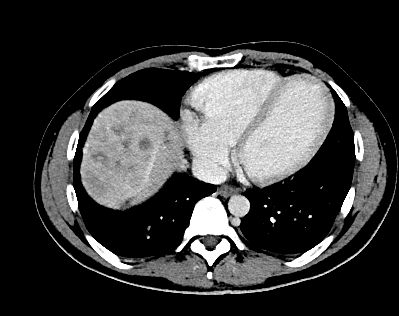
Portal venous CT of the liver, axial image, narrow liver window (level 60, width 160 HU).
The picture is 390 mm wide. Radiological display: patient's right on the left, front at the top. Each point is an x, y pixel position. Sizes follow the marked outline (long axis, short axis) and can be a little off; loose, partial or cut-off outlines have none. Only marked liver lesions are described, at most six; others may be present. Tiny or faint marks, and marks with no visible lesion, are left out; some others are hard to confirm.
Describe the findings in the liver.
There is a nearly isoattenuating mass mainly in the right lobe, measuring about 98 x 62 mm.
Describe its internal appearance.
It measures about 80 HU against about 85 HU in the liver around it.